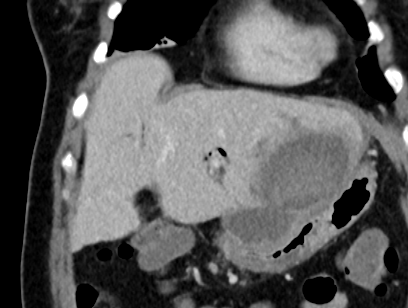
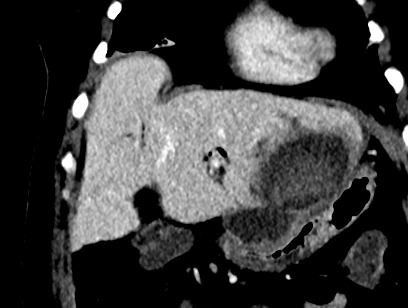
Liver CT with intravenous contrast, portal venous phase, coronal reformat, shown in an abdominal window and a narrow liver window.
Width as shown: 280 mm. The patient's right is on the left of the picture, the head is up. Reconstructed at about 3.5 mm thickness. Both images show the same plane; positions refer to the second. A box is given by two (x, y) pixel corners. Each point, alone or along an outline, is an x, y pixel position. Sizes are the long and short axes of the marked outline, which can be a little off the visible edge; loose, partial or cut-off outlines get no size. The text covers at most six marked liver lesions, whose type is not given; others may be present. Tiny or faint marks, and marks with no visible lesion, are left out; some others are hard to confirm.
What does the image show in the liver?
There is a large poorly enhancing, hypoattenuating mass in the left hepatic lobe.
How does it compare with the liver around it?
It is hypoattenuating to the liver parenchyma by about 60 HU (50 versus 110 HU).
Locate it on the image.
Location on the image: (306, 167).